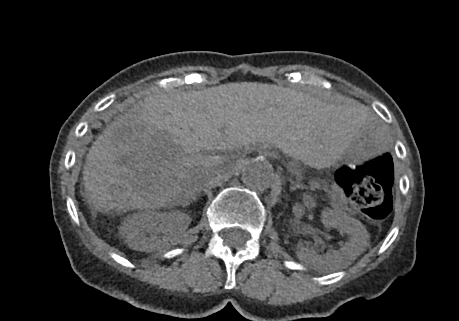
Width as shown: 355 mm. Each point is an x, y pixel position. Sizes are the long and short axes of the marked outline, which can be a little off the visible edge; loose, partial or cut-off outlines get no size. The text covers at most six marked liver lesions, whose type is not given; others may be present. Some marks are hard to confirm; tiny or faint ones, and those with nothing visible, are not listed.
CT of the upper abdomen, axial image, soft-tissue window, W 400 L 50.
On this image: A large lesion is seen mainly in the right lobe. It lies at (149, 159).
Conclusion: Large lesion mainly in the right lobe on this slice.